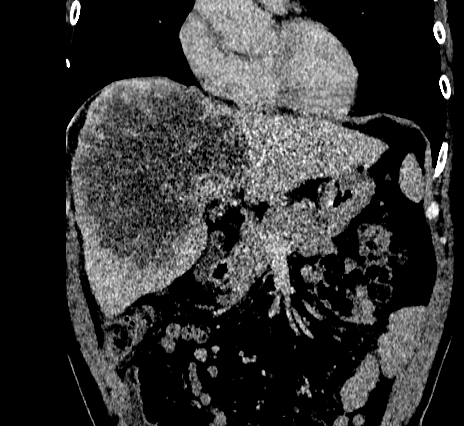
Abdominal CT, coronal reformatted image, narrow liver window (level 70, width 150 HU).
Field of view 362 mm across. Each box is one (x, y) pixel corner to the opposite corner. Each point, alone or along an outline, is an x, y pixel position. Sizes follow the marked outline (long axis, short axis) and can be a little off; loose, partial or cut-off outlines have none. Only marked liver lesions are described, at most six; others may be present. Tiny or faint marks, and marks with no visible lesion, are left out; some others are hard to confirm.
- Findings: Large hypoattenuating lesion mostly in the right hepatic lobe.
- Appearance: Its attenuation is about 35 HU; the adjacent liver is about 75 HU.
- Position: (141, 209).
- Impression: Large hypoattenuating lesion mostly in the right hepatic lobe on this plane.